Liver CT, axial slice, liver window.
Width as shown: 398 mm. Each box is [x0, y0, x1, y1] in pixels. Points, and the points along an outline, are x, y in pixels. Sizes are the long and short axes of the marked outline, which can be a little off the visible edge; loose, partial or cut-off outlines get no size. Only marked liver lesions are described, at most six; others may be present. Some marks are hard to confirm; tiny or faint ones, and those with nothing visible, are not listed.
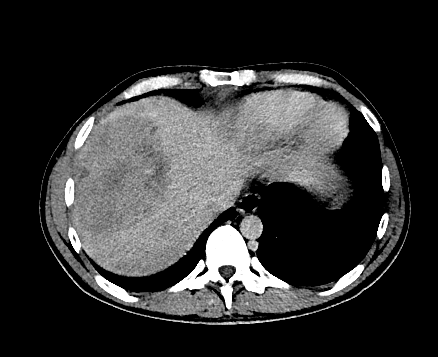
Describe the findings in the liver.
There is an ovoid faintly hypoattenuating mass lesion mostly in the right hepatic lobe, measuring about 117 x 85 mm.
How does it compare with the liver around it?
It is hypoattenuating to the liver parenchyma by about 10 HU (65 versus 75 HU).
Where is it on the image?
Its bounding box is [77, 114, 169, 235].